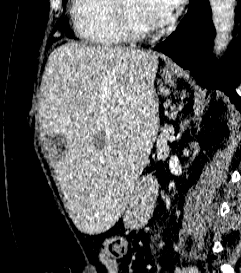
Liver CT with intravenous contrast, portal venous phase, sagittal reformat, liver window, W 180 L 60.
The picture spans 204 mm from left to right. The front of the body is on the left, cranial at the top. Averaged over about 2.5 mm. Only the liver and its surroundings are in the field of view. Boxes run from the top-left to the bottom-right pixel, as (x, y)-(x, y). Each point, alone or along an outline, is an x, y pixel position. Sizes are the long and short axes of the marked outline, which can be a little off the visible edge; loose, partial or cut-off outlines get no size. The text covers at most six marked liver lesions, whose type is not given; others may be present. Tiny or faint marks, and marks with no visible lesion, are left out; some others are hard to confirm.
This plane shows two marked liver lesions. (1) 25 by 23 mm hypoattenuating, poorly enhancing lesion in the liver, within (41, 133)-(68, 161). (2) Poorly enhancing, hypoattenuating lesion, 16 by 13 mm, in the liver, within (93, 131)-(107, 149). Lesion 1's attenuation is about 55 HU; the adjacent liver is about 90 HU.